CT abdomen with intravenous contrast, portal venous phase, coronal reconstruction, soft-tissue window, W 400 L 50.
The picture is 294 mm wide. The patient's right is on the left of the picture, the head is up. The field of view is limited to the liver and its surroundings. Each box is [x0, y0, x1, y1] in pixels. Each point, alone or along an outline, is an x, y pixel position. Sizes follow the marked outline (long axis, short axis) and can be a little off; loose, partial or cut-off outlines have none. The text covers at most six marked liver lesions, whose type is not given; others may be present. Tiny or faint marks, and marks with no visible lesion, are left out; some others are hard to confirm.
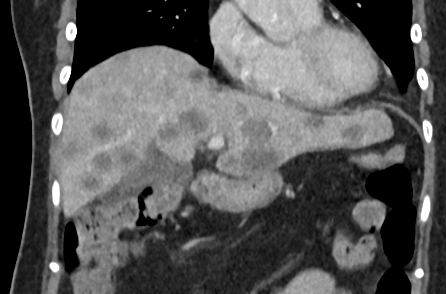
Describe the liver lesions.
This plane shows at least ten marked liver lesions. (1) Hypoattenuating mass lesion in the liver, 51 by 38 mm overall, outline 238,105 246,106 249,117 264,118 267,121 272,132 271,143 279,151 281,156 279,163 273,169 257,179 252,179 242,173 227,169 223,164 223,159 230,155 237,155 243,149 245,144 240,129 243,118 236,111. (2) Lobulated poorly enhancing, hypoattenuating lesion in the liver, 35 by 19 mm overall, within [159, 109, 208, 143]. (3) Hypoattenuating, poorly enhancing lesion in the right lobe, at (122, 158). (4) Rounded hypoattenuating, poorly enhancing focal lesion, 16 by 14 mm, in the right liver lobe, within [92, 121, 114, 143]. (5) Hypoattenuating, poorly enhancing lesion, 15 by 14 mm, in the left hepatic lobe, within [341, 124, 362, 144]. (6) Oval poorly enhancing, hypoattenuating focal lesion, 16 by 12 mm, in the right lobe, within [62, 139, 84, 158].
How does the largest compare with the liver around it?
Lesion 1 is hypoattenuating to the liver parenchyma by about 45 HU (50 versus 95 HU). It enhances only in part, measuring from about 25 to 80 HU. It may consist of adjoining lesions.